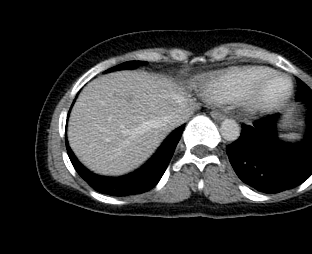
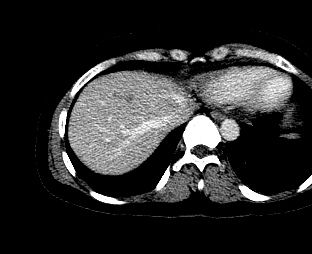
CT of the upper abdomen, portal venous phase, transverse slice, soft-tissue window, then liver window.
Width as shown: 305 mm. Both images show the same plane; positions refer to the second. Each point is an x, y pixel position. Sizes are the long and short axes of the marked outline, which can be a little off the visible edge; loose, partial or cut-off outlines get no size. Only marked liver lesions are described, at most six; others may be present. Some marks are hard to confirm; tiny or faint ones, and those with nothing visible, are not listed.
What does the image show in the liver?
Hypoattenuating lesion in the right liver lobe, anteriorly, about 0.8 x 0.6 cm. At this size it is too small to characterize.
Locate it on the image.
Location on the image: (129, 98).